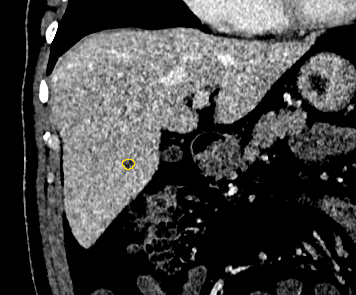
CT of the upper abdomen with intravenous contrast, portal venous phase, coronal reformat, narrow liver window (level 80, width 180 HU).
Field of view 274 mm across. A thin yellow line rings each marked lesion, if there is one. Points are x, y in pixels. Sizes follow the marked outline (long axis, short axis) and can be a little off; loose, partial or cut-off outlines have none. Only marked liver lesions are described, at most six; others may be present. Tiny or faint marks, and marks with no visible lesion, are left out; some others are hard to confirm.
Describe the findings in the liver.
Hypoattenuating focal lesion in the right lobe, about 0.8 cm. At this size it is too small to characterize.